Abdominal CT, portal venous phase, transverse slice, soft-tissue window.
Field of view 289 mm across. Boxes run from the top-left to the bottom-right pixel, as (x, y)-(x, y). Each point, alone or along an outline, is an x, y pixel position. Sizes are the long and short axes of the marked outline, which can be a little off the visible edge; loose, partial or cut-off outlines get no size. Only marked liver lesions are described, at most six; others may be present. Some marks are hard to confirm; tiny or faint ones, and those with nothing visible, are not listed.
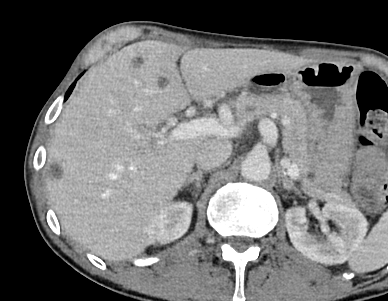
{"findings": "Three focal liver lesions are marked on this slice. (1) Round hypoattenuating focal lesion, in the right hepatic lobe, at (54, 171). This slice passes near its lower end. (2) Hypoattenuating lesion, 9 mm, in the liver, outline (160, 77) (164, 77) (167, 79) (167, 83) (163, 87) (160, 87) (158, 85) (158, 80). (3) Hypoattenuating focal lesion in the liver, at (138, 61). It is larger on the slices below.", "appearance": "Lesion 1 is hypoattenuating to the liver parenchyma by about 85 HU (30 versus 115 HU).", "impression": "Multiple liver lesions. All are hypoattenuating to the liver."}